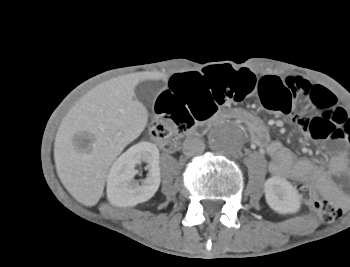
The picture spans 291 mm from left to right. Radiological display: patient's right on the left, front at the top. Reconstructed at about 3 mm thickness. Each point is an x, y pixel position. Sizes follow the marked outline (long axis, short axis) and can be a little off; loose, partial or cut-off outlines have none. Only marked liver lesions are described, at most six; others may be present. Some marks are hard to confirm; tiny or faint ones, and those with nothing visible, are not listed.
Liver CT, axial slice, abdominal window (level 40, width 400 HU).
- Findings: There is a rounded hypoattenuating focal lesion in the right liver lobe, measuring about 2.1 x 2.0 cm.
- Appearance: Its attenuation is about 55 HU; the adjacent liver is about 100 HU.
- Impression: Rounded hypoattenuating focal lesion in the right liver lobe, 2.1 cm on this slice.